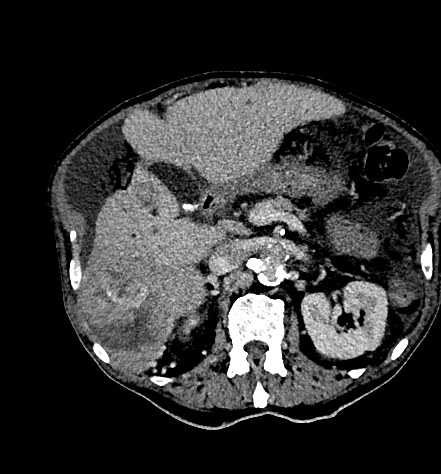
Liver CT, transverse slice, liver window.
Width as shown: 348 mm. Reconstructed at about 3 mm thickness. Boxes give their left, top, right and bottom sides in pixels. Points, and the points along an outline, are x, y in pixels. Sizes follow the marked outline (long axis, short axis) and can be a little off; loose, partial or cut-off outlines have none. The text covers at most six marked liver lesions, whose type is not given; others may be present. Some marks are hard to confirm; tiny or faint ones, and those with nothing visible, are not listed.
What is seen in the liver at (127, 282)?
Large mildly hypoattenuating lesion in the right liver lobe. It is larger on the slices above. It measures about 50 HU against about 60 HU in the liver around it. It could be a cluster of lesions or two adjacent lesions that have merged.
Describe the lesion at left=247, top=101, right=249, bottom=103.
Hypoattenuating lesion in the left lobe, about 3 mm. At this size it is too small to characterize.
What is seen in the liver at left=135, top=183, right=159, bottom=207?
Faintly hypoattenuating lesion in the right lobe, about 23 by 19 mm. It is hypoattenuating to the liver parenchyma by about 15 HU (55 versus 70 HU).